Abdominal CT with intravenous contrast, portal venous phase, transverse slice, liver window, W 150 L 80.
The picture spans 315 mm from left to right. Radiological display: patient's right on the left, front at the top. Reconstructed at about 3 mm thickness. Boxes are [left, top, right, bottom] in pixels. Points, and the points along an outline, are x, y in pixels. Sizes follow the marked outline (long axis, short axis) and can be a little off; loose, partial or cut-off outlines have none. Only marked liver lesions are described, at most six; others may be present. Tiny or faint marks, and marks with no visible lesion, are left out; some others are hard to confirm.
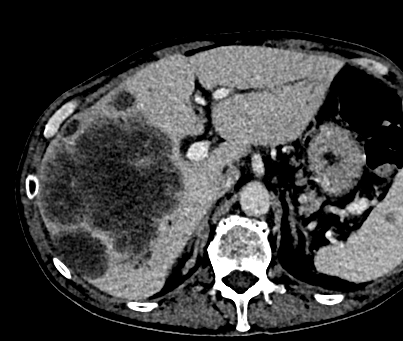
Findings: This slice shows two marked areas that join into one lesion outside it. (1a) 136 x 108 mm hypoattenuating, poorly enhancing part mostly in the right hepatic lobe, within [36, 113, 182, 278]. (1b) 18 x 16 mm poorly enhancing, hypoattenuating part in the right hepatic lobe, anteriorly, within [113, 91, 134, 110]. Part 1a measures about 35 HU against about 90 HU in the liver around it.